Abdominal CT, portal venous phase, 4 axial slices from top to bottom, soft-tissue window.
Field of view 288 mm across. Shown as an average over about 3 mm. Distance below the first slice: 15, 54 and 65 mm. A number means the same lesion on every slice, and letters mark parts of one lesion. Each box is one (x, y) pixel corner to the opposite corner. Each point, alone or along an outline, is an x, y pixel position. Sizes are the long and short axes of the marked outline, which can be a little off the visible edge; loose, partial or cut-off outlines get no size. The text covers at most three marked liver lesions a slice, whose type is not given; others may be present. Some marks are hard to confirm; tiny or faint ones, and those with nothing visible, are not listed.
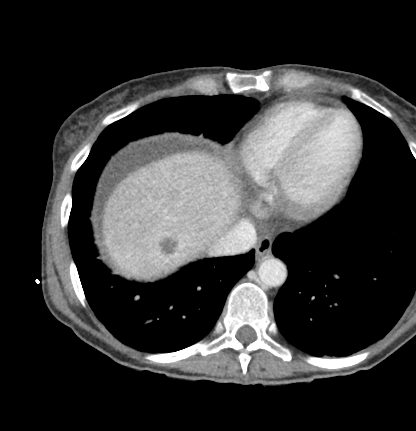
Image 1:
(1) This slice shows a rounded poorly enhancing, hypoattenuating lesion in the right lobe, about 12 by 11 mm. Its attenuation is about 45 HU; the adjacent liver is about 130 HU. It is well circumscribed. Its bounding box is (160, 238) to (176, 253).
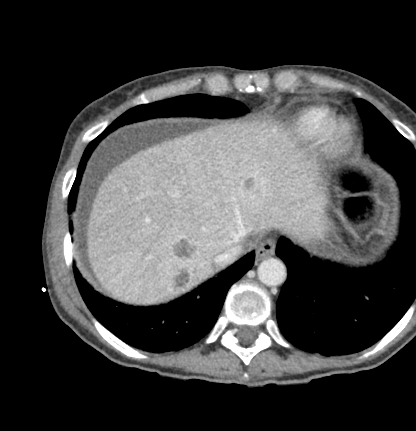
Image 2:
This slice shows three marked liver lesions. (2) 14 by 12 mm round hypoattenuating lesion in the right liver lobe, within (174, 240) to (193, 257). (3) 13 by 10 mm oval hypoattenuating, poorly enhancing lesion in the right lobe, posteriorly, within (174, 270) to (188, 287). (4) Hypoattenuating lesion, in the left lobe, at (249, 182). It is larger on the slices above. Lesion 2's attenuation is about 60 HU; the adjacent liver is about 130 HU.
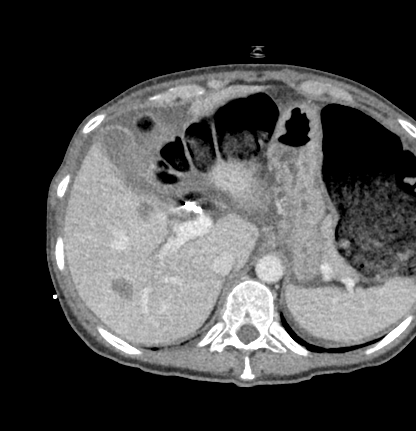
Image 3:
This slice shows two marked liver lesions. (5) 17 by 12 mm ovoid hypoattenuating, poorly enhancing lesion in the right lobe, toward the back, within (112, 278) to (132, 299). (6) 13 by 12 mm round hypoattenuating focal lesion in the right lobe, within (137, 201) to (153, 220). Lesion 5 measures about 60 HU against about 125 HU in the liver around it.
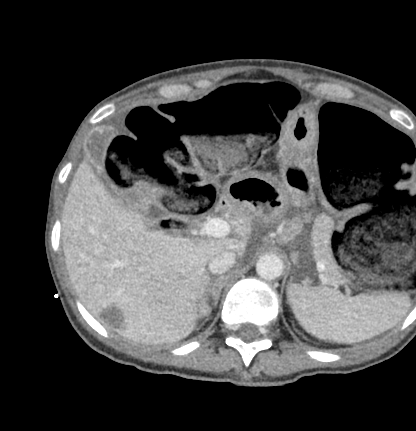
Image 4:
(7) There is a rounded poorly enhancing, hypoattenuating focal lesion in the right lobe, posteriorly, measuring about 18 by 17 mm. Its attenuation is about 50 HU; the adjacent liver is about 130 HU. It lies within (99, 305) to (123, 328).
IMPRESSION: These slices show seven marked liver lesions in both lobes. The largest has a longest axial diameter of 18 mm over all slices, spans 17 mm from top to bottom and holds about 2.5 mL.